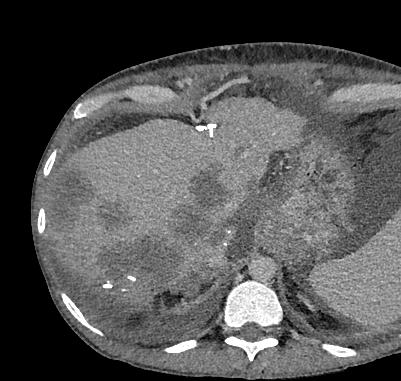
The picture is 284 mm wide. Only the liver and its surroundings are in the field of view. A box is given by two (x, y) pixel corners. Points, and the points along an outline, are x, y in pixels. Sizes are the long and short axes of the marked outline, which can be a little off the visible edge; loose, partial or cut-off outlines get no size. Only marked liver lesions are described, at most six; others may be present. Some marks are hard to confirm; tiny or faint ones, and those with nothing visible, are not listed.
Portal venous abdominal CT, transverse slice, soft-tissue window.
On this image: There are four marked areas on this slice; they are parts of three liver lesions. (1a) Hypoattenuating part, 113 x 45 mm overall, mainly in the right lobe, outline (211, 164) (222, 168) (221, 178) (230, 195) (225, 203) (210, 211) (210, 233) (183, 248) (183, 262) (177, 278) (164, 285) (148, 280) (134, 280) (122, 287) (112, 283) (97, 262) (99, 253) (106, 247) (138, 237) (169, 238) (172, 212) (179, 205) (193, 200) (191, 178). (2) Ovoid poorly enhancing, hypoattenuating mass lesion, 48 x 33 mm, in the right hepatic lobe, outline (67, 166) (75, 166) (84, 172) (93, 185) (95, 194) (90, 202) (80, 207) (78, 217) (71, 226) (64, 230) (56, 231) (50, 227) (47, 218) (46, 204) (48, 188) (56, 173). (1b) Rounded hypoattenuating, poorly enhancing part, 25 x 21 mm, in the right hepatic lobe, outline (106, 201) (118, 202) (126, 208) (130, 217) (128, 224) (113, 229) (106, 229) (103, 227) (97, 216) (97, 208) (101, 203). (3) Hypoattenuating lesion in the liver, at (215, 238). Part 1a's attenuation is about 40 HU; the adjacent liver is about 80 HU. It could be a cluster of lesions or two adjacent lesions that have merged. It contains markedly hyperattenuating material (over 500 HU) at (130, 277).
IMPRESSION: Multiple liver lesions, up to 11.3 cm here. All are hypoattenuating to the liver.